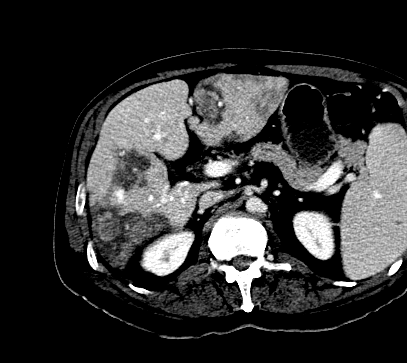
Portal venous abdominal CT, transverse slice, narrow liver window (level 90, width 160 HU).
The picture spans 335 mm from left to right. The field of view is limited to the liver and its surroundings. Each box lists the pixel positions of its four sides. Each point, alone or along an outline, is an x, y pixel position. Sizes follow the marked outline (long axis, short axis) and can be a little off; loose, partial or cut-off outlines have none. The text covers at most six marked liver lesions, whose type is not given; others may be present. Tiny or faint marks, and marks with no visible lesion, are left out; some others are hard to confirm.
On this image: There are at least four marked areas on this slice; they are parts of at least three liver lesions. (1a) 63 by 43 mm poorly enhancing, hypoattenuating part in the right lobe, within left=92, top=207, right=167, bottom=262. (1b) 36 by 36 mm hypoattenuating, poorly enhancing part in the right hepatic lobe, within left=113, top=150, right=150, bottom=189. (2) 35 by 20 mm hypoattenuating lesion mainly in the left lobe, within left=196, top=83, right=220, bottom=124. (3) 14 by 8 mm hypoattenuating, poorly enhancing lesion in the left hepatic lobe, within left=223, top=132, right=239, bottom=143. Part 1a is hypoattenuating to the liver parenchyma by about 50 HU (60 versus 110 HU).
Summary: Multiple liver lesions in both lobes, up to 6.3 cm here. All are hypoattenuating to the liver.